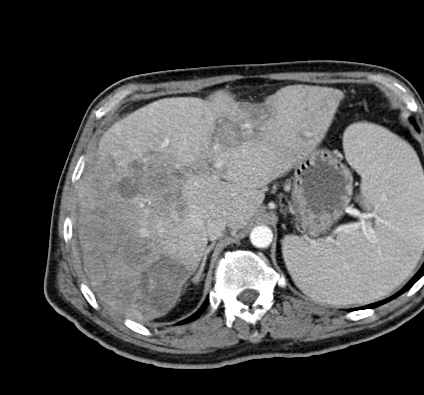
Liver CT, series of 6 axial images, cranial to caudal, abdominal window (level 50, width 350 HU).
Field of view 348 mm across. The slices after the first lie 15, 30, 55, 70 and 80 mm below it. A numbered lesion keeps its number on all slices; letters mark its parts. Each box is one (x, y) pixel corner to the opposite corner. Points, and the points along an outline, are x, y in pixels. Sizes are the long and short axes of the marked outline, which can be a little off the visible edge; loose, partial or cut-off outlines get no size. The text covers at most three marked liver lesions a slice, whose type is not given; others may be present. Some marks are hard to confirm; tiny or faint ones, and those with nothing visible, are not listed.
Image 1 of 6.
One marked liver lesion appears as two separate parts on this slice. (1a) Large hypoattenuating part, mostly in the right hepatic lobe, at (105, 236). (1b) Large lobulated hypoattenuating part in the left lobe, at (227, 133). Part 1a measures about 60 HU against about 95 HU in the liver around it. Its outline is notched, as when neighboring lesions touch.
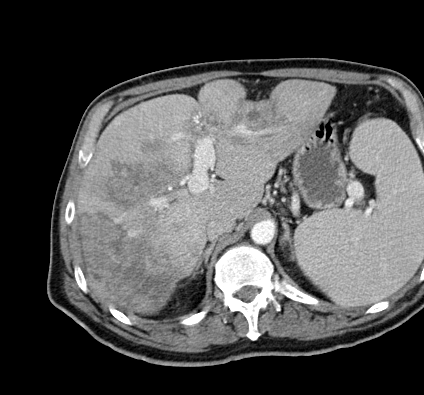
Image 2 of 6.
There are at least five marked areas on this slice; they are parts of at least two liver lesions. (1a) Large hypoattenuating part in the right liver lobe, at (133, 266). (1b) Lobulated hypoattenuating part mainly in the right lobe, 64 by 44 mm overall, within (104, 140) to (178, 210). (1c) 45 by 26 mm hypoattenuating part in the left lobe, subcapsular, within (231, 99) to (285, 132). Part 1a's attenuation is about 60 HU; the adjacent liver is about 90 HU.
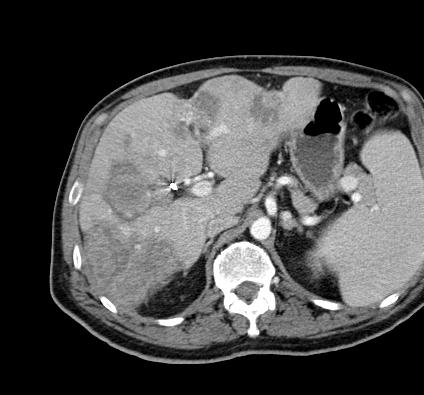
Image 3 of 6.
This slice shows six marked areas, which belong to four liver lesions. (1a) Large hypoattenuating part in the right hepatic lobe, at (127, 266). (1b) 53 by 43 mm hypoattenuating part in the right lobe, within (101, 158) to (153, 222). (2) Oval hypoattenuating mass lesion, 32 by 23 mm, mostly in the left hepatic lobe, within (192, 91) to (219, 129). Part 1a's attenuation is about 65 HU; the adjacent liver is about 105 HU.
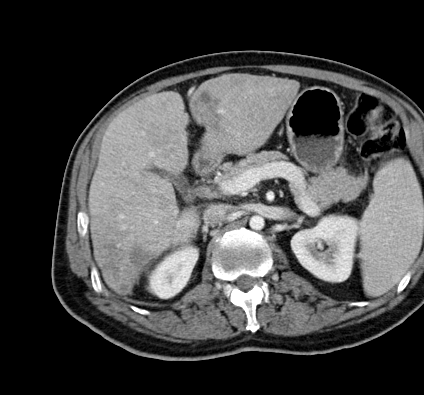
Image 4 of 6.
This slice shows two marked liver lesions. (1) Lobulated hypoattenuating mass lesion, in the right liver lobe, posteriorly, at (119, 266). This slice passes near its lower end. (2) Hypoattenuating lesion, 35 by 22 mm, mainly in the left lobe, within (193, 91) to (219, 131). Lesion 1 measures about 70 HU against about 95 HU in the liver around it. It may consist of adjoining lesions.
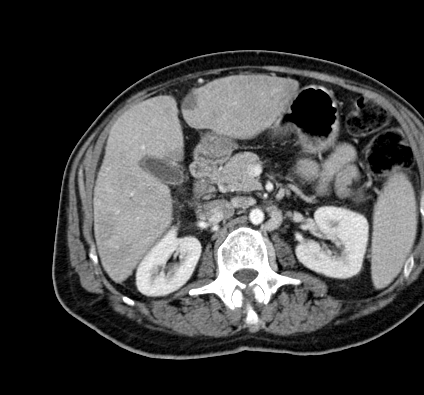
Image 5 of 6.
Three marked liver lesions are seen on this slice. (1) Ovoid faintly hypoattenuating focal lesion, in the right lobe, at (104, 228). It is larger on the slices above. (3) Rounded hypoattenuating lesion, 13 by 11 mm, in the liver, subcapsular, within (183, 95) to (196, 109). (4) Hypoattenuating focal lesion in the liver, at (172, 156). This slice passes near its lower end. Lesion 1 measures about 90 HU against about 105 HU in the liver around it.
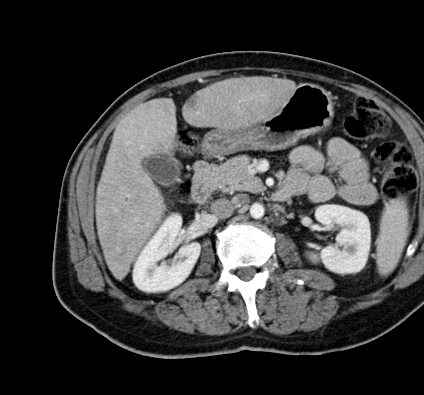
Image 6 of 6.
(3) Hypoattenuating lesion in the liver, subcapsular, about 9 mm. Its bounding box is (186, 98) to (195, 107).
Summary: Seven marked liver lesions are seen on these slices in both lobes.